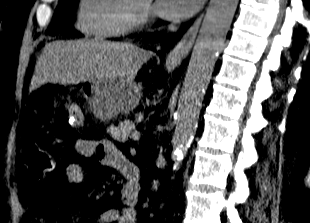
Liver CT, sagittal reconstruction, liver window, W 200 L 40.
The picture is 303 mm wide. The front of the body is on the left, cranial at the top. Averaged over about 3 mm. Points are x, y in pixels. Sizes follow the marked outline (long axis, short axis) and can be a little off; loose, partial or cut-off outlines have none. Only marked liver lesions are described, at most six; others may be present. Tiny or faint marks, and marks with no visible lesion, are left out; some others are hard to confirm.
This plane shows a lesion in the left lobe, abutting the liver capsule. Position: (111, 96).